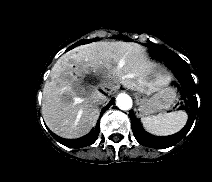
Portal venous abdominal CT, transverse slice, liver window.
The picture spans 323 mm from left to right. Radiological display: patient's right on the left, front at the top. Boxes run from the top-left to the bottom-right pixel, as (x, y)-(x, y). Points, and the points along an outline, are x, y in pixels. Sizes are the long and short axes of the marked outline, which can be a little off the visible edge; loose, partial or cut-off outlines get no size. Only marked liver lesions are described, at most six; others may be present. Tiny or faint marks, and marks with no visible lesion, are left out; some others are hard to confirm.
Two marked liver lesions are seen on this slice. (1) Large hypoattenuating mass lesion, in the liver, at (83, 79). (2) Hypoattenuating mass lesion in the left lobe, at (155, 71). Lesion 1 measures about 85 HU against about 115 HU in the liver around it. It shows heterogeneous contrast enhancement, from about 45 to 105 HU. Its outline is notched, as when neighboring lesions touch.